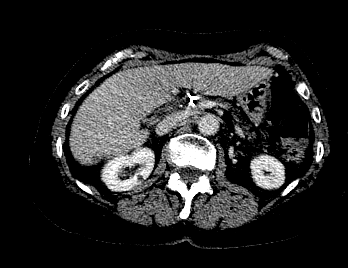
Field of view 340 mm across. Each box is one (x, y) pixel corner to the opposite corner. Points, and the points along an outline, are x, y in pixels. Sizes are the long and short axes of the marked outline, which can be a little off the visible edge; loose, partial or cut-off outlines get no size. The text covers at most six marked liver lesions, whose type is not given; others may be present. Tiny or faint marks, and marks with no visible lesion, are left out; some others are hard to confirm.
CT abdomen, portal venous phase, axial slice, liver window, W 180 L 80.
{"findings": "Hypoattenuating lesion in the right liver lobe. It is larger on the slices above.", "position": "(97, 159).", "impression": "Hypoattenuating lesion in the right liver lobe on this slice."}